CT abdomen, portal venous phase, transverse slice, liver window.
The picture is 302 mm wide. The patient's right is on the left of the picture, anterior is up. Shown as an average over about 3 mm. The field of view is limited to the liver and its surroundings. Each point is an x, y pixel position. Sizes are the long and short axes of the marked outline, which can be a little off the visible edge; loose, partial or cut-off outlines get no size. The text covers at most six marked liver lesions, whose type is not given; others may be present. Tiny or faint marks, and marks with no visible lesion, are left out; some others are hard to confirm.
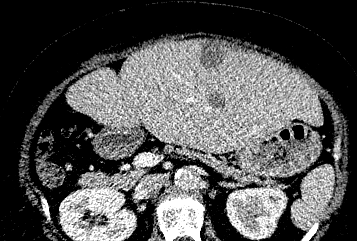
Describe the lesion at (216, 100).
Round hypoattenuating, poorly enhancing lesion in the liver, about 16 by 14 mm. It measures about 55 HU against about 90 HU in the liver around it.
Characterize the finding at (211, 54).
Round hypoattenuating, poorly enhancing lesion in the liver, about 26 by 24 mm. It measures about 50 HU against about 90 HU in the liver around it.